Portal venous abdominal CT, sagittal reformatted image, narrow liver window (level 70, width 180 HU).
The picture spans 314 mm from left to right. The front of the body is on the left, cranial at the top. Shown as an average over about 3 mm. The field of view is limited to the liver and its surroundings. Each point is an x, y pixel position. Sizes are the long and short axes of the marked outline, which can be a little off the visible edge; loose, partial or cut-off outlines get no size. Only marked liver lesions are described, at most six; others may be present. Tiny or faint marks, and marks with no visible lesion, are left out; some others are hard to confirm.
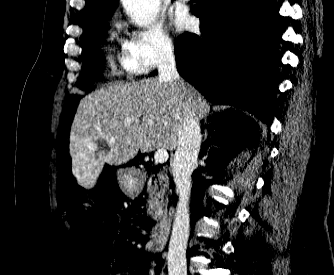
This plane shows a hypoattenuating, poorly enhancing lesion in the left hepatic lobe. Its attenuation is about 40 HU; the adjacent liver is about 90 HU. It lies at (102, 148).